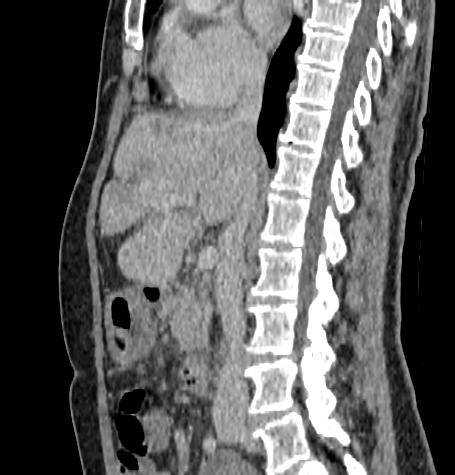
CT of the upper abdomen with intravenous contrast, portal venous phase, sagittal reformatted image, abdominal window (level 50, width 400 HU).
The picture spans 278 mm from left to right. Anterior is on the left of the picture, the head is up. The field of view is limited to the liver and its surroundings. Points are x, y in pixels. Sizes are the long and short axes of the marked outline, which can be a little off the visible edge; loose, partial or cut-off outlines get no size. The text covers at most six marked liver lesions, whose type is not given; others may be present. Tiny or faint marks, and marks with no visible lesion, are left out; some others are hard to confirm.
Two focal liver lesions are marked on this plane. (1) Lobulated hypoattenuating mass lesion, in the left liver lobe, at (124, 189). (2) Hypoattenuating lesion in the left liver lobe, at (161, 126). Lesion 1 is hypoattenuating to the liver parenchyma by about 30 HU (65 versus 95 HU). It is partially enhancing, ranging from about 30 to 85 HU. Its outline is notched, as when neighboring lesions touch.